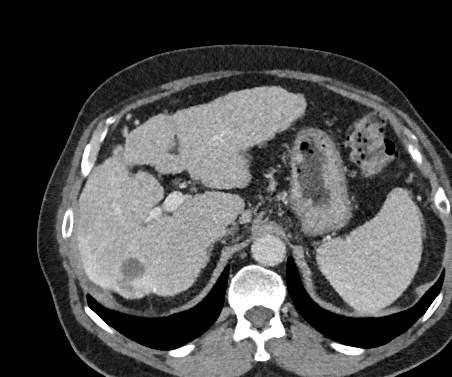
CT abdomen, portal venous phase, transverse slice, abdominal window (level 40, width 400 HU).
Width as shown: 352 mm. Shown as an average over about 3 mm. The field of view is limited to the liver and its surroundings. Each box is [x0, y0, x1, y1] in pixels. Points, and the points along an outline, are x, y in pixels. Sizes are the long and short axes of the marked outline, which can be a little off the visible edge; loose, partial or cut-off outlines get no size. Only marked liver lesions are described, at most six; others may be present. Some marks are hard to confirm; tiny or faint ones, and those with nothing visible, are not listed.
On this image: Hypoattenuating lesion in the right lobe, posteriorly, about 25 by 18 mm overall. It measures about 30 HU against about 115 HU in the liver around it. Its outline is notched, as when neighboring lesions touch. Its margin is well defined. Outline: 130,258 138,260 144,265 145,268 140,276 130,279 126,282 129,288 124,288 123,285 125,279 121,270 121,266 126,260.
Summary: Hypoattenuating lesion in the right lobe, up to 2.5 cm here.